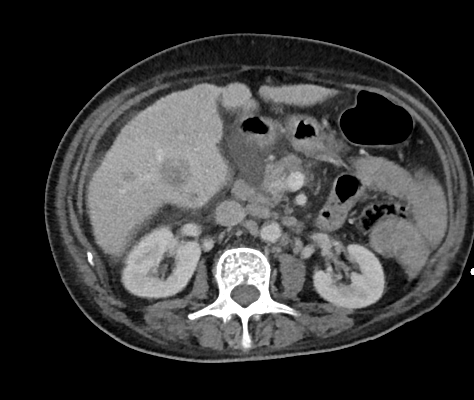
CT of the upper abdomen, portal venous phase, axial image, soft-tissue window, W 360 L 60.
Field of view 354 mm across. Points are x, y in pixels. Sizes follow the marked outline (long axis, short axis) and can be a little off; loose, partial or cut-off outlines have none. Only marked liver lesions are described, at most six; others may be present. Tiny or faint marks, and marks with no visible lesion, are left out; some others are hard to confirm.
Two focal liver lesions are marked on this slice. (1) Rounded hypoattenuating lesion, 2.4 x 2.3 cm, in the liver, at (176, 173). (2) 1.0 x 0.8 cm hypoattenuating lesion in the right liver lobe, at (128, 176). Lesion 1's attenuation is about 75 HU; the adjacent liver is about 110 HU.